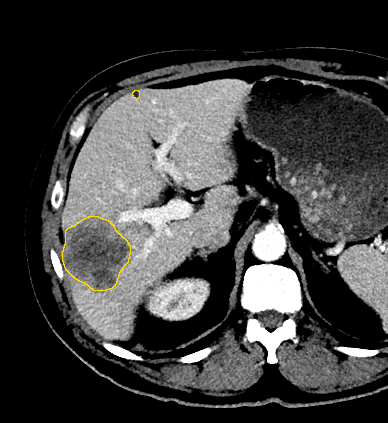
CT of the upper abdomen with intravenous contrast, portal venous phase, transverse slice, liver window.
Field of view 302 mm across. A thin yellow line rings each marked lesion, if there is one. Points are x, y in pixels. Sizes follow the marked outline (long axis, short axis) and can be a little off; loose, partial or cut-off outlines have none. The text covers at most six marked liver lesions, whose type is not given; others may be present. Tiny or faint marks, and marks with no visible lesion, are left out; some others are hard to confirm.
{"findings": "Two marked liver lesions are seen on this slice. (1) Poorly enhancing, hypoattenuating mass lesion, 5.8 x 5.3 cm, in the right hepatic lobe, at (94, 253). (2) 0.5 cm hypoattenuating lesion in the right lobe, toward the front, at (136, 94). Lesion 2 is too small to characterize.", "appearance": "Lesion 1 is hypoattenuating to the liver parenchyma by about 40 HU (50 versus 90 HU).", "impression": "Two liver lesions in the right lobe, the largest 5.8 cm on this slice."}